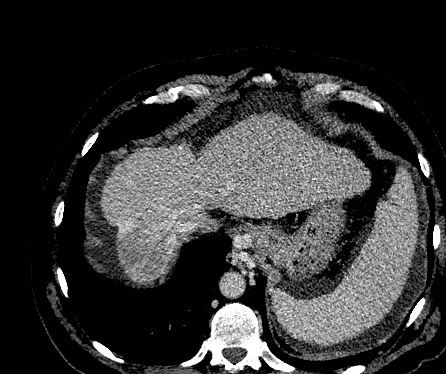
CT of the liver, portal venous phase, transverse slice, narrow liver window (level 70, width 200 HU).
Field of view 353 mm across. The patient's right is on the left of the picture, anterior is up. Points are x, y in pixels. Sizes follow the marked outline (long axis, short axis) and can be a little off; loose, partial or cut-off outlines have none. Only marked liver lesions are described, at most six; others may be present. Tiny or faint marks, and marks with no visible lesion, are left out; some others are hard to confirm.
- Findings: There is a rounded slightly hypoattenuating lesion mostly in the right hepatic lobe, measuring about 46 by 39 mm.
- Appearance: It measures about 70 HU against about 85 HU in the liver around it.
- Impression: Rounded slightly hypoattenuating lesion mostly in the right hepatic lobe, 4.6 cm on this slice.